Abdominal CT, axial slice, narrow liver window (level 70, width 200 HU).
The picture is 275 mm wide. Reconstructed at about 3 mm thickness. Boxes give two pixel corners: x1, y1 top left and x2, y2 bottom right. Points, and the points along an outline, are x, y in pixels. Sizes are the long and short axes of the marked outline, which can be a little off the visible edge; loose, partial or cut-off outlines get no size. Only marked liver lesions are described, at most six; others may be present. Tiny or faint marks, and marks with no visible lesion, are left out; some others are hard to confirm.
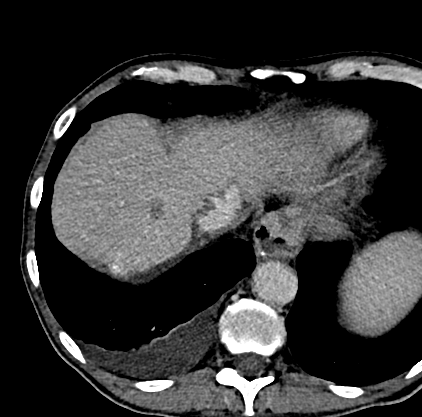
Hypoattenuating focal lesion in the liver, about 12 x 9 mm. Its attenuation is about 55 HU; the adjacent liver is about 85 HU. Its edge follows 154,201 159,201 162,204 162,214 157,218 153,217 150,213 150,205.